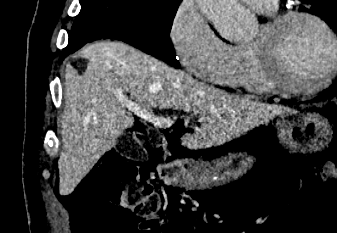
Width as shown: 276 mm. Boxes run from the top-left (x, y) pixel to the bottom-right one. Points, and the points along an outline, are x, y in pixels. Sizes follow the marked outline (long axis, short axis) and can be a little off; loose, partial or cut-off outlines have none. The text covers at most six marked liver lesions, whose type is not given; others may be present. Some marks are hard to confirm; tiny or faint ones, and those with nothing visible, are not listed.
Liver CT, portal venous phase, coronal reformat, liver window, W 200 L 100.
Description: This plane shows a hypoattenuating focal lesion in the right hepatic lobe, about 1.6 x 1.3 cm. It measures about 20 HU against about 115 HU in the liver around it. It is well circumscribed. Position: (70, 56) to (87, 75).
Summary: Hypoattenuating focal lesion in the right hepatic lobe, 1.6 cm on this plane.